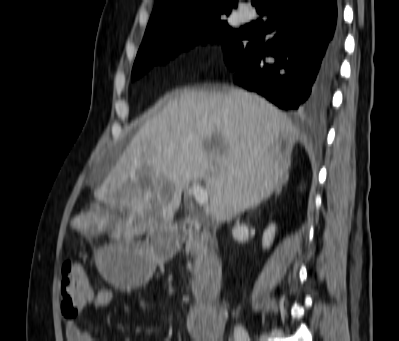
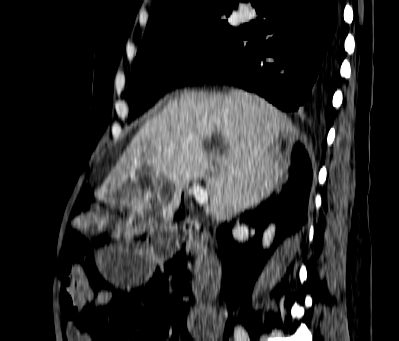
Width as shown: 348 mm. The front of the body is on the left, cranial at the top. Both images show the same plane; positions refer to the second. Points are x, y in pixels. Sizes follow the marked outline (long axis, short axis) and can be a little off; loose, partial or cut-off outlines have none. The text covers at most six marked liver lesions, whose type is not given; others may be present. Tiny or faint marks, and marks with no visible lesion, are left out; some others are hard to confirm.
CT of the liver, portal venous phase, sagittal reformat, shown in an abdominal window and a narrow liver window.
Description: There are at least three marked areas on this plane; they are parts of at least two liver lesions. (1a) Large lobulated hypoattenuating part mainly in the left lobe, at (140, 196). (2) Hypoattenuating mass, in the liver, subcapsular, at (280, 151). (1b) Lobulated hypoattenuating, poorly enhancing part in the liver, at (215, 146). Part 1a measures about 55 HU against about 80 HU in the liver around it. It is partially enhancing, ranging from about 30 to 80 HU. Its outline is notched, as when neighboring lesions touch.
Impression: Multiple liver lesions. All are hypoattenuating to the liver.